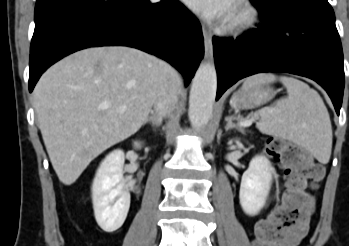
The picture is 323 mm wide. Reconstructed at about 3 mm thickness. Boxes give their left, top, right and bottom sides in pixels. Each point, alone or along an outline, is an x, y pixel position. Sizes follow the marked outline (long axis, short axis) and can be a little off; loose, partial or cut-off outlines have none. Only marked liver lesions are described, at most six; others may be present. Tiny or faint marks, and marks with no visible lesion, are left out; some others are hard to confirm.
Portal venous CT of the liver, coronal reconstruction, abdominal window (level 60, width 360 HU).
{"findings": "There is an oval hypoattenuating focal lesion in the right liver lobe, measuring about 14 x 10 mm.", "appearance": "It measures about 85 HU against about 110 HU in the liver around it.", "position": "(98, 60) (101, 63) (102, 70) (100, 74) (95, 74) (93, 69) (93, 65).", "impression": "Oval hypoattenuating focal lesion in the right liver lobe, up to 1.4 cm here."}